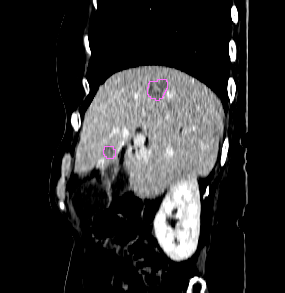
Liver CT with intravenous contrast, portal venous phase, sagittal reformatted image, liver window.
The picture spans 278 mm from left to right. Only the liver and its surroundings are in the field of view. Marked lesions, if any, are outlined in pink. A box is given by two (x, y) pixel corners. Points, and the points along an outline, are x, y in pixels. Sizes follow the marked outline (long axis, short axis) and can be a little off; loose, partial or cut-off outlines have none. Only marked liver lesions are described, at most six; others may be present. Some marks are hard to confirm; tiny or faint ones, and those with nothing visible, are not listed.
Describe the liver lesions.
Two marked liver lesions are seen on this plane. (1) 22 by 17 mm hypoattenuating lesion in the right hepatic lobe, at (156, 90). (2) 12 by 10 mm round hypoattenuating focal lesion in the right hepatic lobe, toward the front, at (109, 152).
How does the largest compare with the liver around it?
Lesion 1 measures about 80 HU against about 110 HU in the liver around it.